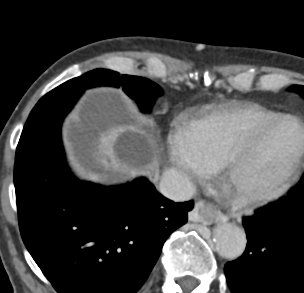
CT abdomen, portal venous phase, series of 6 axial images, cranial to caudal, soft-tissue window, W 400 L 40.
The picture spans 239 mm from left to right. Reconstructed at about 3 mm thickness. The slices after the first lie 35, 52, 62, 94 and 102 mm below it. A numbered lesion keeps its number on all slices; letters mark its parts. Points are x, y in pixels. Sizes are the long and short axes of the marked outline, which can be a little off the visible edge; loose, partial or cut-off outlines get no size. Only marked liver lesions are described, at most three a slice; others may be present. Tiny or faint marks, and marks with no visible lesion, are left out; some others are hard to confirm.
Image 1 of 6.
(1) A round hypoattenuating lesion is seen in the liver; it measures about 3.3 x 2.8 cm on this slice. It is hypoattenuating to the liver parenchyma by about 65 HU (5 versus 70 HU).
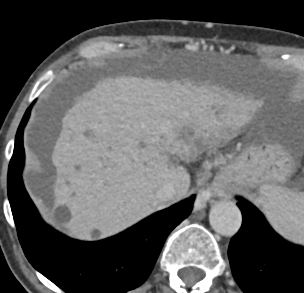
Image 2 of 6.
This slice shows at least six marked liver lesions. (2) Hypoattenuating mass, 3.1 x 2.4 cm, mainly in the left lobe, at (187, 138). (3) 1.5 x 1.4 cm round hypoattenuating focal lesion in the right hepatic lobe, posteriorly, at (62, 215). (4) Oval hypoattenuating, poorly enhancing lesion, in the right liver lobe, at (89, 134). This slice passes near its lower end. Lesion 2 measures about 60 HU against about 85 HU in the liver around it. It enhances only in part, measuring from about 30 to 90 HU.
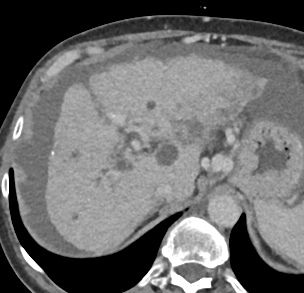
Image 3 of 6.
At least four marked liver lesions are seen on this slice. (2) Large hypoattenuating mass lesion mainly in the left lobe, at (193, 129). (5) Hypoattenuating lesion, 0.8 cm, in the liver, at (150, 105). (6) Hypoattenuating lesion in the left liver lobe, at (254, 90). At this size, lesion 5 is too small to characterize. Lesion 2 is hypoattenuating to the liver parenchyma by about 45 HU (45 versus 90 HU). It is partially enhancing, ranging from about 5 to 75 HU.
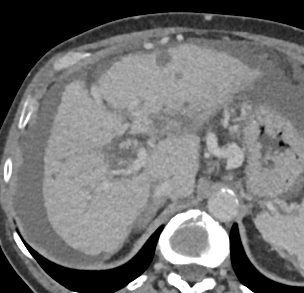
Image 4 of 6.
Four marked liver lesions are seen on this slice. (2) Hypoattenuating lesion, in the left lobe, at (186, 123). (7) Hypoattenuating focal lesion, 1.4 x 1.2 cm, in the left lobe, at (163, 58). (8) Hypoattenuating focal lesion in the left hepatic lobe, at (178, 75). It is larger on the slices below. At this size, lesion 8 is too small to characterize.
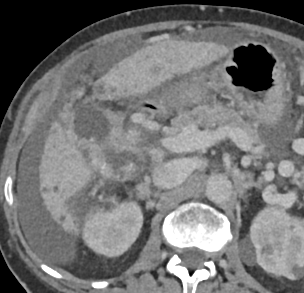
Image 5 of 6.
This slice shows three marked liver lesions. (9) Hypoattenuating lesion in the left lobe, at (154, 69). It is larger on the slices below. (10) Hypoattenuating lesion, 0.5 cm, in the right hepatic lobe, posteriorly, at (62, 218). (11) 0.4 cm hypoattenuating lesion in the right lobe, at (55, 188). Lesions 10 and 11 are too small to characterize.
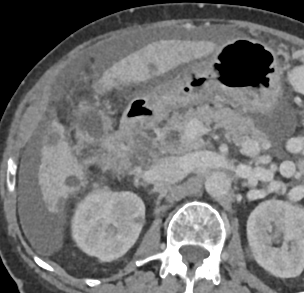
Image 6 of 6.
Three marked liver lesions are seen on this slice. (12) Rounded hypoattenuating lesion in the right liver lobe, at (52, 137). This slice passes near its upper end. (13) Hypoattenuating lesion, 1.2 x 1.0 cm, in the right lobe, at (72, 181). (9) 0.8 cm hypoattenuating lesion in the left hepatic lobe, at (153, 68). Lesion 12 is hypoattenuating to the liver parenchyma by about 55 HU (30 versus 85 HU).
IMPRESSION: The scan holds more than 15 marked liver lesions in both lobes.